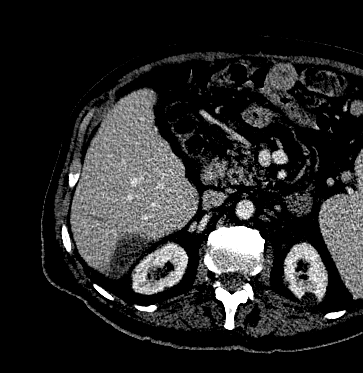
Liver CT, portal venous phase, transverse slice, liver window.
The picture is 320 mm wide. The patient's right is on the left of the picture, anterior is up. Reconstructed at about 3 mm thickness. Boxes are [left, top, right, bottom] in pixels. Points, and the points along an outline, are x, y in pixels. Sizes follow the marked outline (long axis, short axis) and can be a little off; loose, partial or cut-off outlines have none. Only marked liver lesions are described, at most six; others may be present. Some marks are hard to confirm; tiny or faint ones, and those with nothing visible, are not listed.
There is an ovoid hypoattenuating, poorly enhancing mass lesion in the right hepatic lobe, toward the back, subcapsular, measuring about 4.4 x 2.5 cm. It measures about 35 HU against about 95 HU in the liver around it. Outline: 125,234 138,234 145,237 149,240 150,243 148,248 141,254 140,257 128,267 120,272 114,272 109,270 108,267 118,240.